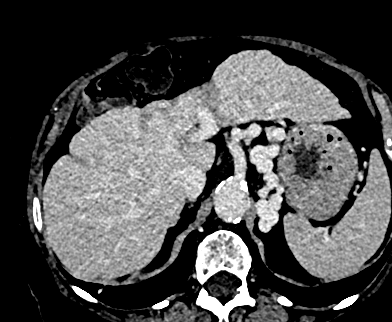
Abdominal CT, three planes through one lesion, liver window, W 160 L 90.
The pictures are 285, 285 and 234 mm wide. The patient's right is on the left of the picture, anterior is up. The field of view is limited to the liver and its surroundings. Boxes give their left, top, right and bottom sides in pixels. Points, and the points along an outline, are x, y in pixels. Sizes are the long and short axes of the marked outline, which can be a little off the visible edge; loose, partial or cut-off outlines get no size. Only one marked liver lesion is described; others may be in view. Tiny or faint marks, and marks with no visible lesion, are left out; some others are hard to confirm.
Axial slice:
This slice shows an oval hypoattenuating lesion in the left hepatic lobe, about 18 x 13 mm. Its attenuation is about 95 HU; the adjacent liver is about 120 HU. Location on the image: left=199, top=83, right=218, bottom=106.
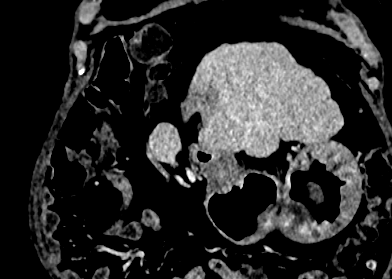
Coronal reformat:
Location on the image: (208, 94).
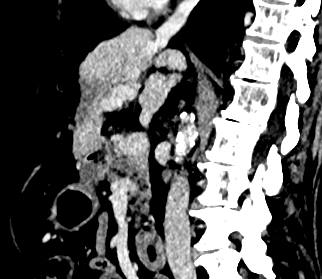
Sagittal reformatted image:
It lies at (94, 91).
IMPRESSION: Oval hypoattenuating lesion in the left hepatic lobe.